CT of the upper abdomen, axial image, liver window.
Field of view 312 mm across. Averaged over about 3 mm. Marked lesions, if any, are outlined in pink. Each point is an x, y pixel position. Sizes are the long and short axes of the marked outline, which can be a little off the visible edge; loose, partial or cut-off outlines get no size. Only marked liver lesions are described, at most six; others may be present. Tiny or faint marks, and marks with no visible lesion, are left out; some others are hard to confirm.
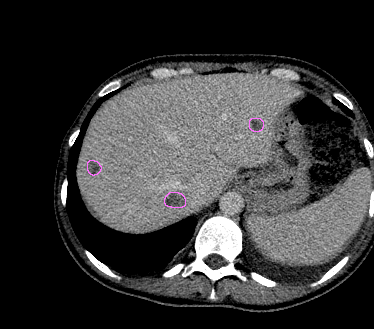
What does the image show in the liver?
Three focal liver lesions are marked on this slice. (1) 17 by 12 mm ovoid hypoattenuating lesion in the liver, at (173, 199). (2) Round hypoattenuating lesion, 11 by 11 mm, in the left lobe, at (255, 124). (3) Round hypoattenuating lesion, 12 by 10 mm, in the right hepatic lobe, at (93, 167).
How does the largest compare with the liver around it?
Lesion 1's attenuation is about 50 HU; the adjacent liver is about 90 HU.